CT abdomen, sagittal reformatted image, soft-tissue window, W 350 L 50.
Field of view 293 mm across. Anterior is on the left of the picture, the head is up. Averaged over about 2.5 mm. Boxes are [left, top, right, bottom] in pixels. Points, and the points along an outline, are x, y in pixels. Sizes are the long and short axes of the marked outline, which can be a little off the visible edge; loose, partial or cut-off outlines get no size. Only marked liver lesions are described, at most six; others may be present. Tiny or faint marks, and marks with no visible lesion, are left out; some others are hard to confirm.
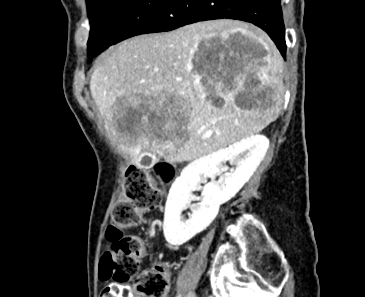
Findings: Two marked liver lesions are seen on this plane. (1) Large hypoattenuating lesion, in the right hepatic lobe, at (234, 63). (2) 67 x 53 mm hypoattenuating lesion in the right hepatic lobe, within [109, 90, 191, 155]. Lesion 1 is hypoattenuating to the liver parenchyma by about 65 HU (60 versus 125 HU). Its attenuation is heterogeneous, from about 30 to 120 HU. It could be a cluster of lesions or two adjacent lesions that have merged. Its margin is well defined.
Conclusion: Multiple liver lesions in the right lobe.